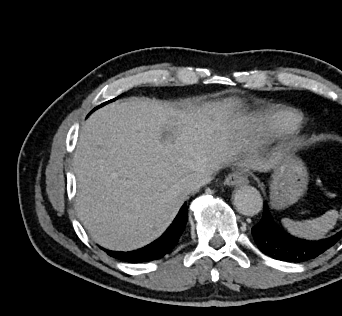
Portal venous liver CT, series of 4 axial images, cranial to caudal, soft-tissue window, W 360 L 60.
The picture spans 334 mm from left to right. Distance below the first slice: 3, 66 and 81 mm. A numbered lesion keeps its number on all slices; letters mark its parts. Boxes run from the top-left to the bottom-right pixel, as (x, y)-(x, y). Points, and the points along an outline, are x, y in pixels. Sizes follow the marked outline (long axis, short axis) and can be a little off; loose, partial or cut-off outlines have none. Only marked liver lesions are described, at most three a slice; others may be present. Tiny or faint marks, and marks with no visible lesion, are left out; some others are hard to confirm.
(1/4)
Three focal liver lesions are marked on this slice. (1) Hypoattenuating lesion in the liver, at (169, 133). (2) Hypoattenuating lesion, in the left liver lobe, at (265, 154). (3) Hypoattenuating lesion, 0.3 cm, in the right lobe, within (97, 146)-(100, 147). Lesion 3 is too small to characterize. Lesion 1 measures about 70 HU against about 95 HU in the liver around it.
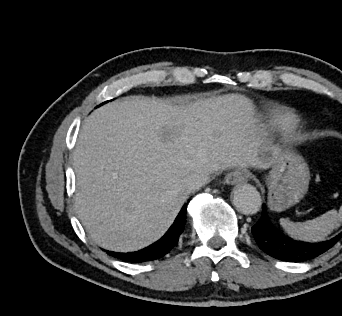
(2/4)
This slice shows at least two marked liver lesions. (1) Round hypoattenuating focal lesion, 2.3 x 2.0 cm, in the liver, within (158, 124)-(180, 143). (2) 2.0 x 1.6 cm hypoattenuating lesion in the left hepatic lobe, within (257, 144)-(272, 163). Lesion 1 measures about 70 HU against about 95 HU in the liver around it.
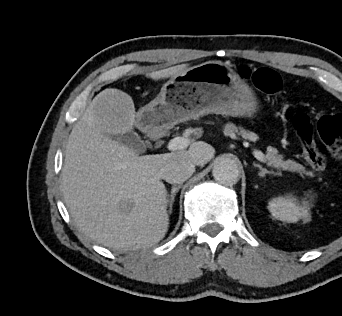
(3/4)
Two focal liver lesions are marked on this slice. (4) 4.2 x 3.8 cm slightly hypoattenuating mass mainly in the right lobe, subcapsular, within (92, 93)-(132, 129). (5) Rounded hypoattenuating lesion, in the right lobe, at (125, 206). This slice passes near its upper end. Lesion 4's attenuation is about 65 HU; the adjacent liver is about 75 HU.
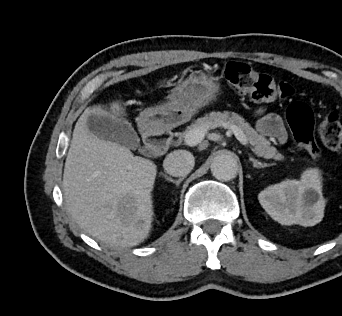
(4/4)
At least two marked liver lesions are seen on this slice. (5) Lobulated hypoattenuating lesion in the right hepatic lobe, 4.3 x 3.0 cm overall, outline (126, 193) (133, 195) (136, 199) (136, 217) (144, 221) (141, 227) (137, 227) (133, 222) (127, 225) (123, 224) (116, 217) (113, 208) (108, 209) (104, 207) (104, 205) (108, 202) (114, 205) (117, 199) (121, 195). (4) Hypoattenuating lesion, in the right lobe, at (116, 110). It is larger on the slices above. Lesion 5's attenuation is about 65 HU; the adjacent liver is about 90 HU. It could be a cluster of lesions or two adjacent lesions that have merged.
Impression: These slices show five marked liver lesions in both lobes.